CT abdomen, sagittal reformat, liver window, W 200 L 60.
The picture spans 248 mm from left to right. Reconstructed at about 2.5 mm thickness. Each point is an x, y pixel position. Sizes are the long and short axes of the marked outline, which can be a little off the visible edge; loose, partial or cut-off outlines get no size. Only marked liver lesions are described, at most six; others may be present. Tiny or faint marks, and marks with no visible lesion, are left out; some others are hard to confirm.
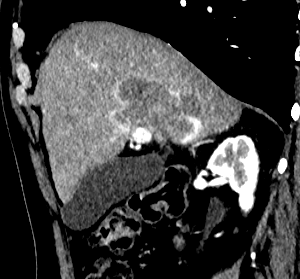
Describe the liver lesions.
There is a lobulated hypoattenuating mass in the liver, measuring about 70 x 48 mm overall.
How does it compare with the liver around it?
It is hypoattenuating to the liver parenchyma by about 20 HU (60 versus 80 HU). Its outline is notched, as when neighboring lesions touch.